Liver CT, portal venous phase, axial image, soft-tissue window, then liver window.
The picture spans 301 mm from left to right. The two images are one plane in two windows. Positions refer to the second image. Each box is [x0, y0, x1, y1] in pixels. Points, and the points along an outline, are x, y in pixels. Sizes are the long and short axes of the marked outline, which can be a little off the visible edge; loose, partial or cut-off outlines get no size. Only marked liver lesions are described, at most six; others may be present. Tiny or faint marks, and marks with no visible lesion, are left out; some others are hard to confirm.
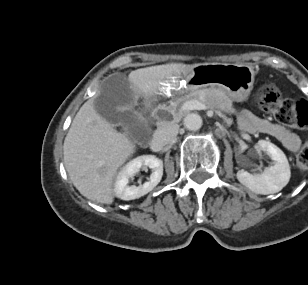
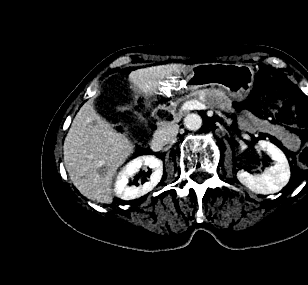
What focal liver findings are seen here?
This slice shows a rounded hypoattenuating lesion in the right lobe, about 1.3 x 1.2 cm.
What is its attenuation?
It is hypoattenuating to the liver parenchyma by about 25 HU (80 versus 105 HU).
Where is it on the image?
Its edge follows 102,165 107,166 109,169 107,174 104,176 100,175 97,172 97,169.